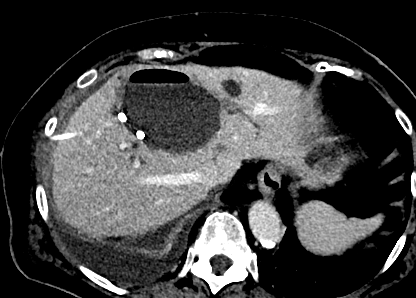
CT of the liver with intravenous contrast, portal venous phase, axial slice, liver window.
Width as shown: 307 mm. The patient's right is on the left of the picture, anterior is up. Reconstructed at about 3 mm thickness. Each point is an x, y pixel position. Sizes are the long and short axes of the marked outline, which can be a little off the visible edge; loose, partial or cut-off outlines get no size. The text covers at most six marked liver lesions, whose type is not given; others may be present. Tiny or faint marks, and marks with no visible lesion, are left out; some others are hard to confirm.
Description: This slice shows at least two marked liver lesions. (1) 78 x 57 mm oval hypoattenuating lesion in the liver, at (160, 106). (2) 15 x 12 mm hypoattenuating lesion in the left hepatic lobe, at (232, 88). Lesion 1's attenuation is about 20 HU; the adjacent liver is about 85 HU. Its attenuation is heterogeneous. A markedly hyperattenuating focus of over 1000 HU lies within it.
Impression: Multiple liver lesions, up to 7.8 cm here.